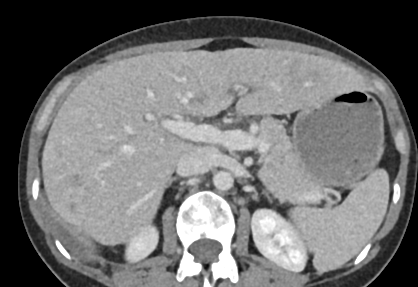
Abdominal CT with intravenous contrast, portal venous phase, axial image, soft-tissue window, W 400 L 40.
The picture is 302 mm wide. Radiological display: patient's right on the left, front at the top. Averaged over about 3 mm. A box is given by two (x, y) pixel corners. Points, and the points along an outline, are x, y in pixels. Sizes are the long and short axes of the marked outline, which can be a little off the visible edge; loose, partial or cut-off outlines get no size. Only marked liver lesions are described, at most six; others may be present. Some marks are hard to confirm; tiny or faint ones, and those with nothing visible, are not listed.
FINDINGS: At least three marked liver lesions are seen on this slice. (1) 1.3 x 0.9 cm ovoid hypoattenuating lesion in the left hepatic lobe, within (191, 93)-(207, 105). (2) Hypoattenuating focal lesion, 0.8 cm, in the right liver lobe, within (70, 175)-(79, 184). (3) 0.5 cm hypoattenuating lesion in the right lobe, toward the back, within (70, 204)-(74, 210). At this size, lesions 2 and 3 are too small to characterize. Lesion 1's attenuation is about 70 HU; the adjacent liver is about 100 HU.
Impression: Multiple liver lesions in both lobes, up to 1.3 cm here. All are hypoattenuating to the liver.